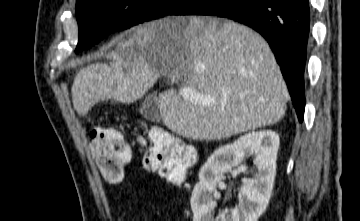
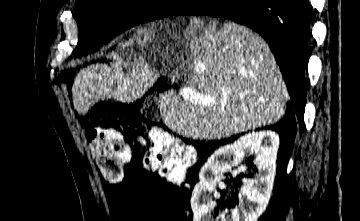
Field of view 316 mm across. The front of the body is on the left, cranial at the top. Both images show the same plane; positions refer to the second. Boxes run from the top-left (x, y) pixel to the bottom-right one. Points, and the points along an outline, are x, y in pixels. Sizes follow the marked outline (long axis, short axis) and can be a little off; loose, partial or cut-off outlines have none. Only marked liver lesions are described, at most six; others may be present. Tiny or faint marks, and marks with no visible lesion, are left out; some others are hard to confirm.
CT of the liver, portal venous phase, sagittal reconstruction, shown in an abdominal window and a narrow liver window.
{"findings": "This plane shows two marked liver lesions. (1) Hypoattenuating, poorly enhancing lesion, 86 by 59 mm overall, mainly in the right lobe, subcapsular, within (113, 17) to (206, 80). (2) Hypoattenuating lesion in the right liver lobe, abutting the liver capsule, at (220, 23). Only its margin lies in this plane.", "appearance": "Lesion 1 measures about 50 HU against about 90 HU in the liver around it. It may consist of adjoining lesions.", "impression": "Two liver lesions in the right lobe, the largest 8.6 cm on this plane."}